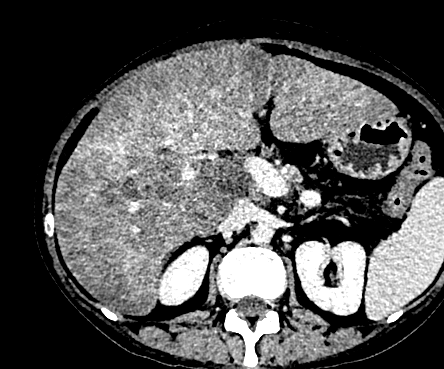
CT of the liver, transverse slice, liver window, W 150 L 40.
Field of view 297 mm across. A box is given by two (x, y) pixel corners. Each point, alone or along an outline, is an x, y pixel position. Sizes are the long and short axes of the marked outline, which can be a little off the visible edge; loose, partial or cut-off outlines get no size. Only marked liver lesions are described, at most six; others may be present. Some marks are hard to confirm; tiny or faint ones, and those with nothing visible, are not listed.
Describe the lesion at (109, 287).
Lobulated faintly hypoattenuating lesion in the right hepatic lobe, posteriorly, subcapsular. It is hypoattenuating to the liver parenchyma by about 15 HU (35 versus 50 HU). It may consist of adjoining lesions.
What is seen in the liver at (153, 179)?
Large slightly hypoattenuating lesion mainly in the right lobe. It is hypoattenuating to the liver parenchyma by about 10 HU (45 versus 55 HU). Its outline is notched, as when neighboring lesions touch.
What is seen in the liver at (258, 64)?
Faintly hypoattenuating lesion in the left hepatic lobe, abutting the liver capsule. Its attenuation is about 30 HU; the adjacent liver is about 45 HU.